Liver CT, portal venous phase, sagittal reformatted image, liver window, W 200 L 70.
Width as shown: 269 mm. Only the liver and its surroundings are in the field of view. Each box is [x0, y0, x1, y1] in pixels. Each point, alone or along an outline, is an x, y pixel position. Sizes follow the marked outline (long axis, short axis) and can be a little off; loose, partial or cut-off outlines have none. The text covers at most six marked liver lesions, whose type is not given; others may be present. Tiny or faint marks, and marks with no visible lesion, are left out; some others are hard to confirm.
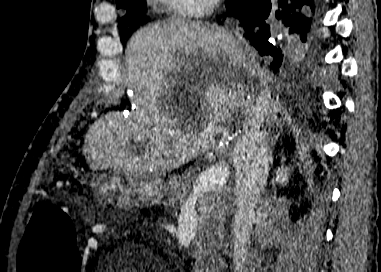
Findings: This plane shows at least two marked liver lesions. (1) Hypoattenuating, poorly enhancing lesion in the liver, 7.4 x 6.3 cm overall, outline 189,41 206,47 219,48 237,58 239,64 257,79 259,91 255,97 251,97 239,85 211,88 207,92 210,111 203,128 197,132 179,133 174,128 172,120 167,118 157,105 157,98 172,51. (2) Hypoattenuating, poorly enhancing lesion, in the left lobe, at (140, 148). Lesion 1 measures about 40 HU against about 80 HU in the liver around it. It may consist of adjoining lesions.
Conclusion: Multiple liver lesions, up to 7.4 cm here.